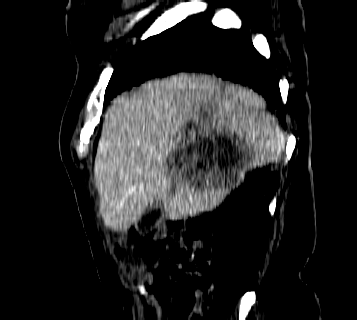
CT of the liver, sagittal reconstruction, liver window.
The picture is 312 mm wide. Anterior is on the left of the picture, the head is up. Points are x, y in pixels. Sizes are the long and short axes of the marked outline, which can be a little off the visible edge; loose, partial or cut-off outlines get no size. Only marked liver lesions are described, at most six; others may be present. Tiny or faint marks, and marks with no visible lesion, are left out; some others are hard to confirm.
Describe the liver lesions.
There is a hypoattenuating lesion in the right liver lobe, measuring about 82 x 77 mm.
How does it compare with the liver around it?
It is hypoattenuating to the liver parenchyma by about 45 HU (60 versus 105 HU). Its attenuation is heterogeneous, from about 25 to 85 HU.